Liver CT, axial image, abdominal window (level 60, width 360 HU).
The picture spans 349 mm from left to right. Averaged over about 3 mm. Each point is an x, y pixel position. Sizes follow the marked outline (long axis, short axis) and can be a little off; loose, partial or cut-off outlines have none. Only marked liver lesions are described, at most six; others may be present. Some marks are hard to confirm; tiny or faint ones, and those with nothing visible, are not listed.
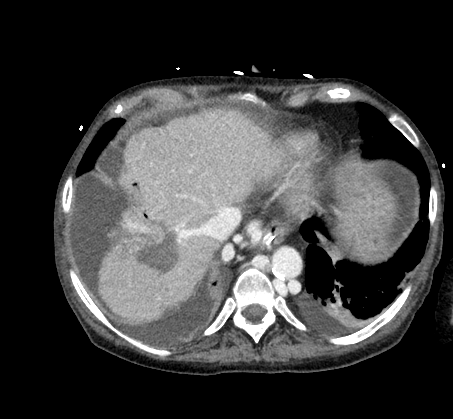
{"findings": "A hypoattenuating mass is seen in the right liver lobe.", "appearance": "Its attenuation is about 60 HU; the adjacent liver is about 120 HU. Its attenuation is heterogeneous, from about 40 to 110 HU.", "position": "It lies at (159, 253).", "impression": "Hypoattenuating mass in the right liver lobe."}